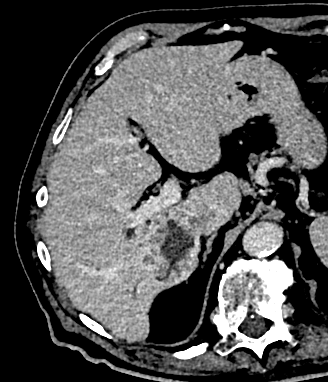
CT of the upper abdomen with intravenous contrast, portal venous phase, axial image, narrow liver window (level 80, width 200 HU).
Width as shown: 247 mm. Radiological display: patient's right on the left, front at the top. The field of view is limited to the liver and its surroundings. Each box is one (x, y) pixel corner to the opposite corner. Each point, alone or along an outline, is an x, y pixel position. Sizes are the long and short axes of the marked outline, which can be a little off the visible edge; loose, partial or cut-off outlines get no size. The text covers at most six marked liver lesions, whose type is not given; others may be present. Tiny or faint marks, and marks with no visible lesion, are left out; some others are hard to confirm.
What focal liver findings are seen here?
Large lobulated hypoattenuating lesion mainly in the right lobe.
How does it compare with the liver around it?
It is hypoattenuating to the liver parenchyma by about 50 HU (60 versus 110 HU). It is partially enhancing, ranging from about 15 to 110 HU. It could be a cluster of lesions or two adjacent lesions that have merged.
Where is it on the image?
Position: (173, 241).